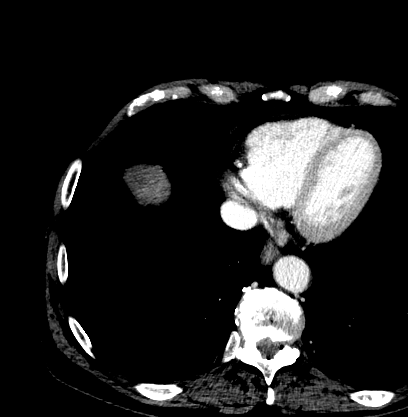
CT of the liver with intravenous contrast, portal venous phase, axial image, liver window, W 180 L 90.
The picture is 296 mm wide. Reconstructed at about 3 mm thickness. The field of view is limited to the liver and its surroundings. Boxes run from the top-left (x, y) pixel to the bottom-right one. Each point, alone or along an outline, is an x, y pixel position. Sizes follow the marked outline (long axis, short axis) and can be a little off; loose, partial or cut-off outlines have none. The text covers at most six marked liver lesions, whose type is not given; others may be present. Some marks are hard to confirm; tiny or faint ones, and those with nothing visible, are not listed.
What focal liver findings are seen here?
This slice shows a lesion mainly in the right lobe, subcapsular.
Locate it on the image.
Location on the image: (145, 180).